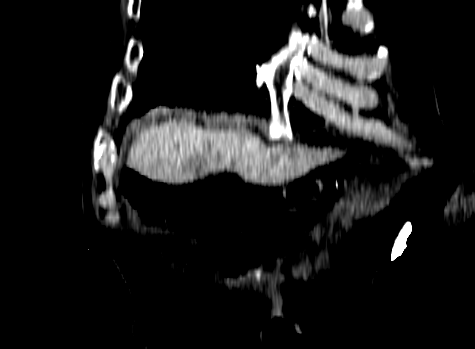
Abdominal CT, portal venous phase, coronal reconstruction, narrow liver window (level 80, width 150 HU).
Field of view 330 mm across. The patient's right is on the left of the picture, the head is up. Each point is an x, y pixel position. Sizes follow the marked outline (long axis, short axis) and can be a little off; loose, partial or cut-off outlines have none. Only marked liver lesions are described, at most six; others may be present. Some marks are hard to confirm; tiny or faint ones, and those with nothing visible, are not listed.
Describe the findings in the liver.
A hypoattenuating lesion is seen in the left lobe; it measures about 18 by 15 mm on this plane.
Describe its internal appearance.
It measures about 80 HU against about 100 HU in the liver around it.
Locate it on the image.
Location on the image: (197, 162).